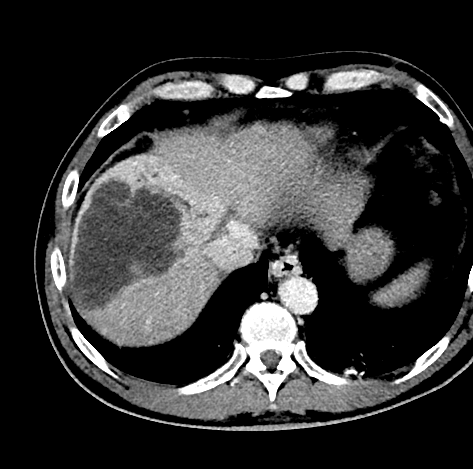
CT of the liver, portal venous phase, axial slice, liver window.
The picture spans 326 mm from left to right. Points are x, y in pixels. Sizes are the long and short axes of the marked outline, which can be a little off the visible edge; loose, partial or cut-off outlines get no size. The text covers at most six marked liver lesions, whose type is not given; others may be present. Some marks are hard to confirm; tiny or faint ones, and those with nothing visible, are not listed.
There is a hypoattenuating lesion mostly in the right hepatic lobe, measuring about 9.9 x 7.4 cm. It is hypoattenuating to the liver parenchyma by about 60 HU (25 versus 85 HU).